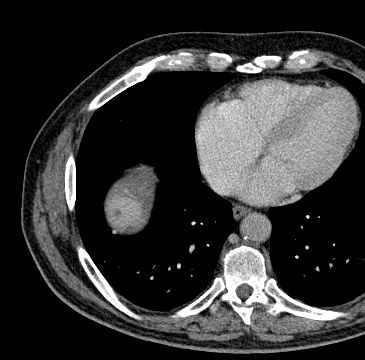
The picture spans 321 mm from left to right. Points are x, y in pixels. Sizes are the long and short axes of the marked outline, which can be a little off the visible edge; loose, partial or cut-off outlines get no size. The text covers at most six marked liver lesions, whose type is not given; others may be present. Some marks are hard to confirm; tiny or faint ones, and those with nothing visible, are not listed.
CT of the liver with intravenous contrast, portal venous phase, transverse slice, soft-tissue window.
{"findings": "Two focal liver lesions are marked on this slice. (1) Lesion in the right hepatic lobe, at (138, 186). This slice passes near its upper end. (2) Hypoattenuating lesion, 4 mm, in the right lobe, at (117, 212). At this size, lesion 2 is too small to characterize.", "impression": "Two liver lesions in the right lobe on this slice."}